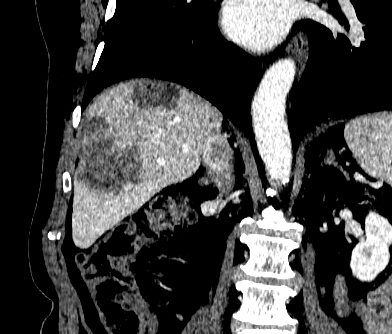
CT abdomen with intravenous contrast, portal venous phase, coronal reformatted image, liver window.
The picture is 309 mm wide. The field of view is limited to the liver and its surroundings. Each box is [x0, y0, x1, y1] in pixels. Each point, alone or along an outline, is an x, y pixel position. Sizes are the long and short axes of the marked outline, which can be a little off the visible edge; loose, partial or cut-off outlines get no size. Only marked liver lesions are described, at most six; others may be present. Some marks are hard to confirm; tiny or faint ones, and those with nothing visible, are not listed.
- Findings: This plane shows two marked liver lesions. (1) Hypoattenuating lesion, 67 x 52 mm, in the right liver lobe, outline 87,116 104,116 110,129 115,131 125,145 134,143 137,146 141,162 140,180 138,183 121,193 106,194 96,193 95,191 90,190 78,179 77,172 80,164 78,152 81,145 80,128 82,120. (2) Ovoid hypoattenuating mass, 39 x 26 mm, in the right liver lobe, outline 141,78 159,78 174,82 179,87 179,97 176,101 176,106 173,109 168,110 160,109 159,107 155,107 154,109 141,109 140,107 136,106 131,98 132,85 134,82.
- Appearance: Lesion 1 measures about 55 HU against about 110 HU in the liver around it. It is partially enhancing, ranging from about 30 to 95 HU.
- Impression: Two liver lesions in the right lobe, the largest 6.7 cm on this plane.